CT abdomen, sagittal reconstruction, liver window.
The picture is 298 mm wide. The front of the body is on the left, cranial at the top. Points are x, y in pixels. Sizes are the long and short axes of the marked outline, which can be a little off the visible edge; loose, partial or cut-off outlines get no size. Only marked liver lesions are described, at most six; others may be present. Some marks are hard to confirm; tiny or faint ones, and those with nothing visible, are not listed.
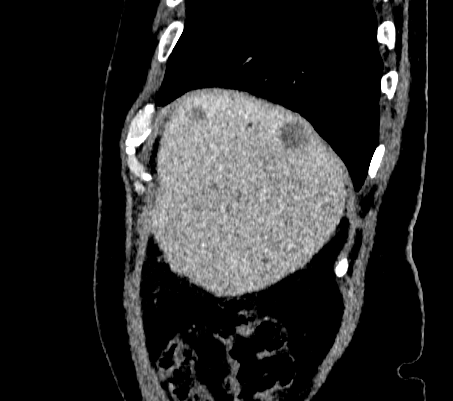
Findings: This plane shows three marked liver lesions. (1) Rounded hypoattenuating lesion, 21 x 20 mm, in the right hepatic lobe, posteriorly, at (293, 136). (2) Rounded hypoattenuating lesion, 11 x 10 mm, in the right hepatic lobe, at (197, 114). (3) Hypoattenuating lesion in the right lobe, at (249, 126). Only its margin lies in this plane. Lesion 1's attenuation is about 50 HU; the adjacent liver is about 90 HU.
Summary: Three liver lesions in the right lobe, the largest 2.1 cm on this plane. All are hypoattenuating to the liver.